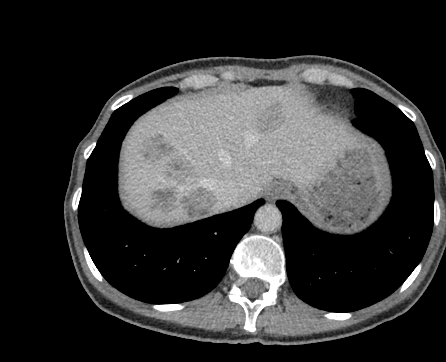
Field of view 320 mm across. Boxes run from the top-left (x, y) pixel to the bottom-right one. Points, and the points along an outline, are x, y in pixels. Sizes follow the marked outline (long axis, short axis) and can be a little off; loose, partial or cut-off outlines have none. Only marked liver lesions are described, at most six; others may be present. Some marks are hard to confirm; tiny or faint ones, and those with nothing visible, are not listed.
CT of the liver, portal venous phase, axial image, soft-tissue window, W 400 L 40.
Three marked liver lesions are seen on this slice. (1) Poorly enhancing, hypoattenuating lesion mainly in the right lobe, 48 x 20 mm overall, within (150, 186) to (215, 215). (2) Hypoattenuating mass lesion in the liver, 43 x 21 mm overall, outline 158,134 161,135 173,147 174,151 177,154 186,159 192,166 193,174 184,182 178,183 173,180 167,174 166,165 162,160 150,161 144,158 142,151 145,140 151,136. (3) Oval hypoattenuating lesion, 26 x 19 mm, in the left hepatic lobe, within (255, 102) to (284, 133). Lesion 1 is hypoattenuating to the liver parenchyma by about 45 HU (55 versus 100 HU). It could be a cluster of lesions or two adjacent lesions that have merged.